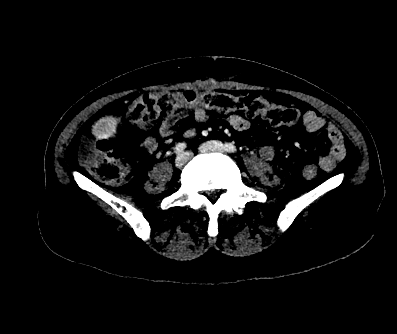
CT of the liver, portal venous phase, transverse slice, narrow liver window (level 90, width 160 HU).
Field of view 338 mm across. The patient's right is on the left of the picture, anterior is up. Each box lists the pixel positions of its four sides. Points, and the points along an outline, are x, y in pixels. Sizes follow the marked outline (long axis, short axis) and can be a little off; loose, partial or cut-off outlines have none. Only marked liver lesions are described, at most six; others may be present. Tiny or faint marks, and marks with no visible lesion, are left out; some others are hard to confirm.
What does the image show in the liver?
An oval lesion is seen in the right liver lobe, anteriorly. It is larger on the slices above.
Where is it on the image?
Position: (103, 129).